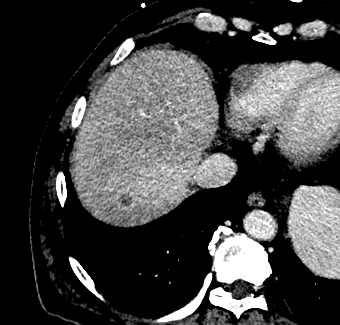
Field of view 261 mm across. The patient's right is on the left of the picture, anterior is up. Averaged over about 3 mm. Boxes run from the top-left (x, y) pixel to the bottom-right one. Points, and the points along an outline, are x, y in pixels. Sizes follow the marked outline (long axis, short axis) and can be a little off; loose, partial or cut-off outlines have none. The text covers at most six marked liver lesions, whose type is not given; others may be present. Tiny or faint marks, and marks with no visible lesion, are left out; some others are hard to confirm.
Liver CT with intravenous contrast, portal venous phase, transverse slice, narrow liver window (level 80, width 180 HU).
This slice shows a hypoattenuating, poorly enhancing focal lesion in the right hepatic lobe, about 10 x 9 mm. It is hypoattenuating to the liver parenchyma by about 35 HU (55 versus 90 HU). Location on the image: (120, 194) to (131, 205).